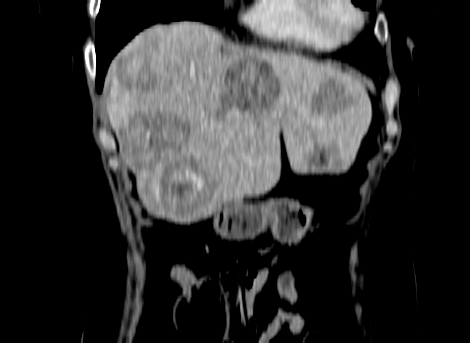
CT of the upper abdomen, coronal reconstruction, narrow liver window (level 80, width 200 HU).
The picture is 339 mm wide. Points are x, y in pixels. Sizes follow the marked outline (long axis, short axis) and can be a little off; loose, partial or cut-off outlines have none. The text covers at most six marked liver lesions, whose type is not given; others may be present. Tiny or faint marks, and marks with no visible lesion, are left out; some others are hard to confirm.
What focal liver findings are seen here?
Six marked liver lesions are seen on this plane. (1) Lobulated hypoattenuating lesion, 9.2 x 5.1 cm overall, in the liver, at (154, 140). (2) Hypoattenuating mass, 5.5 x 4.4 cm, in the left lobe, at (249, 85). (3) Lobulated slightly hypoattenuating lesion in the liver, at (134, 71). (4) 3.2 x 2.9 cm rounded hypoattenuating lesion in the left liver lobe, at (331, 97). (5) Hypoattenuating focal lesion in the left lobe, at (322, 155). (6) Hypoattenuating lesion, in the left liver lobe, at (224, 51).
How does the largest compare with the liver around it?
Lesion 1 measures about 80 HU against about 100 HU in the liver around it. It may consist of adjoining lesions.